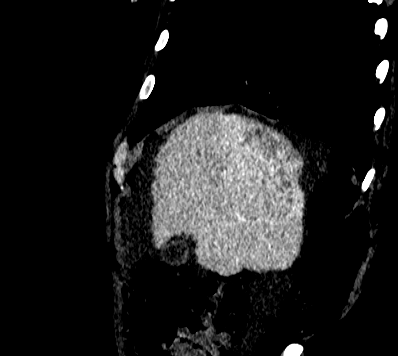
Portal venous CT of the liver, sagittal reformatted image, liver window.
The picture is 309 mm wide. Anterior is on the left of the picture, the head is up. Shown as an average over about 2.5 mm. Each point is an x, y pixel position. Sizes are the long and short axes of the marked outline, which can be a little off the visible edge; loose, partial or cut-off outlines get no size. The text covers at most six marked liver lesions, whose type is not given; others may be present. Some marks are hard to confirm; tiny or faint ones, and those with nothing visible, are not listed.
This plane shows two marked liver lesions. (1) Hypoattenuating mass, in the right lobe, posteriorly, at (274, 150). (2) Hypoattenuating lesion, in the right lobe, toward the back, at (290, 199). Lesion 1 measures about 95 HU against about 115 HU in the liver around it. Its outline is notched, as when neighboring lesions touch.